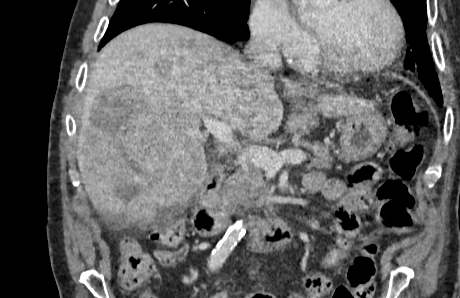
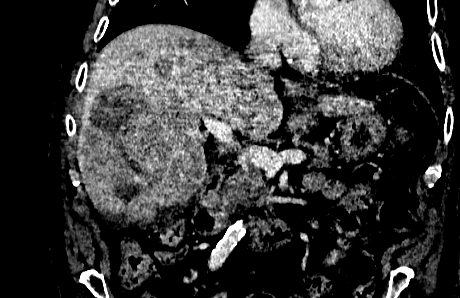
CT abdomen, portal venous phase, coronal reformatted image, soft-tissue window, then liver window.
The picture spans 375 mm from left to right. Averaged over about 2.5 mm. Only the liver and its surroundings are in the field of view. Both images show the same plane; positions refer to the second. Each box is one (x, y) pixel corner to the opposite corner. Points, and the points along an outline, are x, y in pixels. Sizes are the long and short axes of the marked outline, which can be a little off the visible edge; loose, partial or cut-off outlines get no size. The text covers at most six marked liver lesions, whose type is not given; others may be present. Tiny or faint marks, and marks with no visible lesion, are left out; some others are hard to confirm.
Three focal liver lesions are marked on this plane. (1) Large hypoattenuating lesion, in the right hepatic lobe, at (135, 164). (2) Round hypoattenuating lesion, 1.7 x 1.5 cm, in the right liver lobe, within (154, 58) to (171, 78). (3) Hypoattenuating lesion in the liver, at (181, 42). Lesion 1's attenuation is about 80 HU; the adjacent liver is about 105 HU. It is partially enhancing, ranging from about 35 to 105 HU.